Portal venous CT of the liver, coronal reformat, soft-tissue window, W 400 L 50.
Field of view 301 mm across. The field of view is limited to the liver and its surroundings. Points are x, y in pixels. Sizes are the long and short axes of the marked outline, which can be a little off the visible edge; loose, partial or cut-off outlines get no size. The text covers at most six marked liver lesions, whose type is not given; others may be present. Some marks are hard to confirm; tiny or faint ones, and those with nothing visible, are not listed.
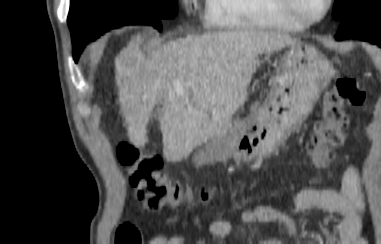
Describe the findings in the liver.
There is a hypoattenuating lesion in the liver.
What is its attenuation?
It measures about 75 HU against about 100 HU in the liver around it.
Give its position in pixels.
Position: (190, 101).